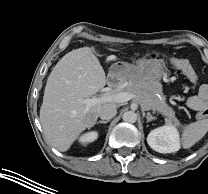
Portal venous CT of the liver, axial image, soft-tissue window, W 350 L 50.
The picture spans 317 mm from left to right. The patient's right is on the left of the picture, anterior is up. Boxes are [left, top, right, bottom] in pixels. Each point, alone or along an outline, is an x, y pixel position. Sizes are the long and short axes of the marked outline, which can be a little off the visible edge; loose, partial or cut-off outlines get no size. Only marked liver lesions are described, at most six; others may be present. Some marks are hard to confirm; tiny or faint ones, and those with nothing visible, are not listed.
There is a round hypoattenuating lesion in the right liver lobe, measuring about 23 x 20 mm. It is hypoattenuating to the liver parenchyma by about 20 HU (70 versus 90 HU). Outline: 89,112 91,113 94,113 95,114 95,121 92,124 90,125 87,125 83,123 82,119 85,114.